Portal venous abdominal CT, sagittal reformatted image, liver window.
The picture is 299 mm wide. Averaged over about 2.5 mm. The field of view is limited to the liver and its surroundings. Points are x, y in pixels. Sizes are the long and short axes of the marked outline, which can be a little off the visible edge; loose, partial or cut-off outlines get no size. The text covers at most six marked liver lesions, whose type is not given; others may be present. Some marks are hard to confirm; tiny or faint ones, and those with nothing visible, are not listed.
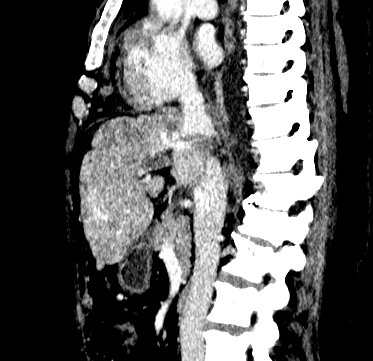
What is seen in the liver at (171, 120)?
Hypoattenuating lesion mainly in the left lobe. This plane passes near its edge. Its attenuation is about 95 HU; the adjacent liver is about 115 HU.
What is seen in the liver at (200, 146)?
Hypoattenuating lesion in the liver. It measures about 95 HU against about 125 HU in the liver around it.
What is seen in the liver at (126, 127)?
Slightly hypoattenuating lesion in the left liver lobe. Its attenuation is about 90 HU; the adjacent liver is about 105 HU. It may consist of adjoining lesions.